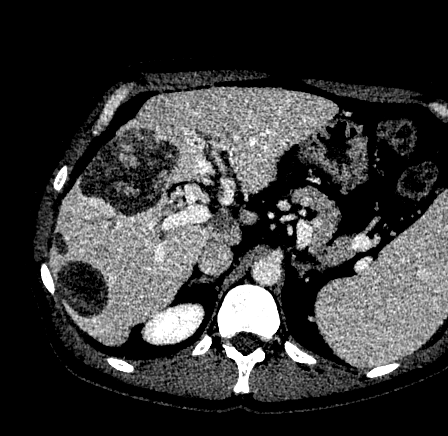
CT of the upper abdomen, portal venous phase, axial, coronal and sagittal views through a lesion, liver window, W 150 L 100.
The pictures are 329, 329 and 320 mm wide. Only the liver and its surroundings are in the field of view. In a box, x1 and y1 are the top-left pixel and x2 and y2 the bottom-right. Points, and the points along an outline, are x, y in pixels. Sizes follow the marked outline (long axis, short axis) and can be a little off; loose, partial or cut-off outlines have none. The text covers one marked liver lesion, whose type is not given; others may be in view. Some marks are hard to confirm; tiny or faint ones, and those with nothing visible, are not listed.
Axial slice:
An ovoid hypoattenuating, poorly enhancing lesion is seen in the right hepatic lobe; it measures about 15 by 9 mm on this slice. It is hypoattenuating to the liver parenchyma by about 60 HU (50 versus 110 HU). It is well defined. Its outline runs through 57,234 62,237 66,244 67,249 64,253 58,252 54,246 54,238.
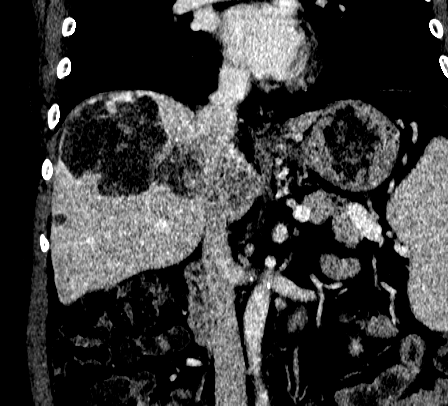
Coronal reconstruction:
10 by 8 mm. Its edge follows 58,214 62,214 66,218 66,220 62,224 56,224 54,222 54,217.
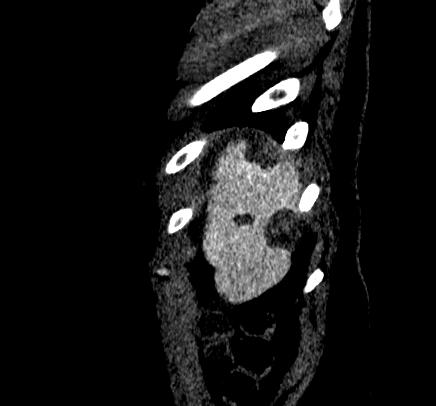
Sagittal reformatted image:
14 by 8 mm. Outline: 243,214 248,214 253,218 251,224 238,224 235,221 235,217 237,215.
Summary: The lesion is 1.0 x 1.5 x 0.8 cm in extent (transverse x anteroposterior x craniocaudal), about 0.61 mL.